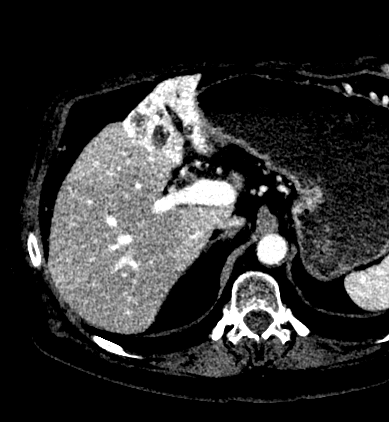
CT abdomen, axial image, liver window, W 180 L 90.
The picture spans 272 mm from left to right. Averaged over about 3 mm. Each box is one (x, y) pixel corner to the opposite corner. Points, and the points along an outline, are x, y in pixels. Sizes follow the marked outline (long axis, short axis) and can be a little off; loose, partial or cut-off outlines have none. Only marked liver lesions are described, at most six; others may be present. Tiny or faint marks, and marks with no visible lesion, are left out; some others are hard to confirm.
Findings: There is a hypoattenuating lesion in the liver. It could be a cluster of lesions or two adjacent lesions that have merged. It lies at (142, 122).
Conclusion: Hypoattenuating lesion in the liver on this slice.